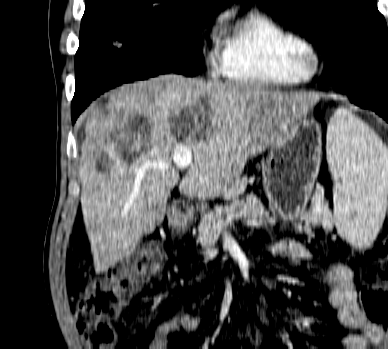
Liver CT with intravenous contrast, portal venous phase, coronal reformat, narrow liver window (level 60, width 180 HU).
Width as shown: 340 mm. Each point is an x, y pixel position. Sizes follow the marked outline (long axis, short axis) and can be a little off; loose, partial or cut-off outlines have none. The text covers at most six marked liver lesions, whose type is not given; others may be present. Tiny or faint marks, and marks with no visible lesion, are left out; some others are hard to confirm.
{"findings": "This plane shows four marked areas that join into one lesion outside it. (1a) Hypoattenuating, poorly enhancing part, 50 x 39 mm, in the liver, at (192, 124). (1b) 48 x 33 mm hypoattenuating part mainly in the right lobe, at (129, 144). (1c) 22 x 16 mm oval poorly enhancing, hypoattenuating part in the right lobe, at (104, 163). (1d) Hypoattenuating part, in the right lobe, at (103, 111).", "appearance": "Part 1a measures about 40 HU against about 85 HU in the liver around it."}